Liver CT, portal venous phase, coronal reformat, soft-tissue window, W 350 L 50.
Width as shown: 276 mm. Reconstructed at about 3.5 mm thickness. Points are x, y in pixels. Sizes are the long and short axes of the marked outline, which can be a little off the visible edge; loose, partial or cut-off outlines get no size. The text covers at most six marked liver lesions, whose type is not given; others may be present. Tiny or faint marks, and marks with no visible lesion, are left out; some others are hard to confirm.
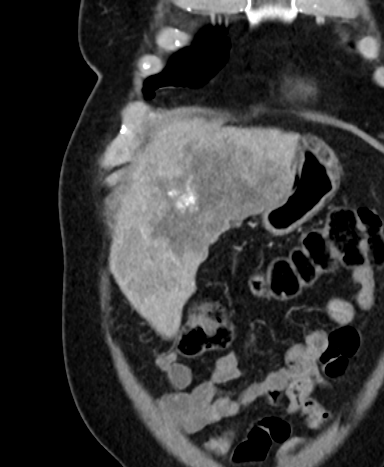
This plane shows a large hypoattenuating lesion mainly in the left lobe. It is hypoattenuating to the liver parenchyma by about 35 HU (65 versus 100 HU). It is partially enhancing, ranging from about 35 to 100 HU. It may consist of adjoining lesions. It lies at (223, 177).